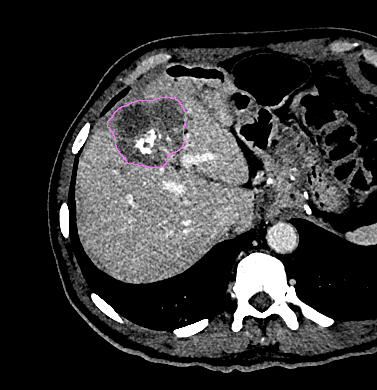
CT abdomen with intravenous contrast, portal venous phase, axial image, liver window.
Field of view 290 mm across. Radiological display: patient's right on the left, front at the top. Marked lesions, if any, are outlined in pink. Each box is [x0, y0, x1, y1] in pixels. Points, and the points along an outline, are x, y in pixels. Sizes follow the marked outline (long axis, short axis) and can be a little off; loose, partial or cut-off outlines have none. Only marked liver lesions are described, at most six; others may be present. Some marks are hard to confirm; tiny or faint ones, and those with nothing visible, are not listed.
Description: There is a heterogeneous lesion mostly in the right hepatic lobe, measuring about 6.1 x 5.4 cm. It is heterogeneous, ranging from about 35 to 190 HU. It contains markedly hyperattenuating material (over 300 HU) at (140, 143).
Summary: Heterogeneous lesion mostly in the right hepatic lobe, up to 6.1 cm here.